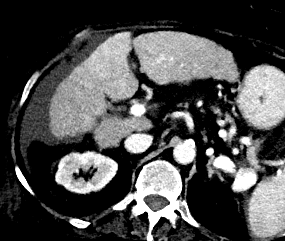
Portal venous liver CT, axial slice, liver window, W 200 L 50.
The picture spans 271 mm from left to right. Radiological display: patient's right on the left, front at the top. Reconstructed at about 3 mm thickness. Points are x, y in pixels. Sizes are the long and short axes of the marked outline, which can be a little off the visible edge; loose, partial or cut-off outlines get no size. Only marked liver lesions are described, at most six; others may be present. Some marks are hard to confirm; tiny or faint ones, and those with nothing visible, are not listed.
Slightly hyperattenuating mass in the liver. It is larger on the slices above. It measures about 105 HU against about 90 HU in the liver around it. Position: (112, 48).